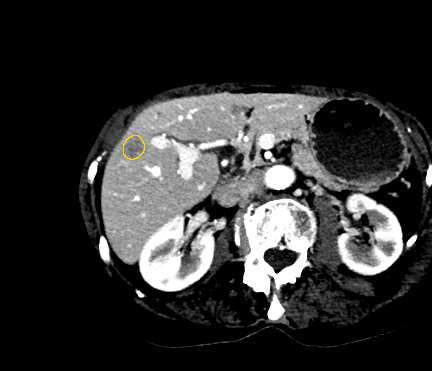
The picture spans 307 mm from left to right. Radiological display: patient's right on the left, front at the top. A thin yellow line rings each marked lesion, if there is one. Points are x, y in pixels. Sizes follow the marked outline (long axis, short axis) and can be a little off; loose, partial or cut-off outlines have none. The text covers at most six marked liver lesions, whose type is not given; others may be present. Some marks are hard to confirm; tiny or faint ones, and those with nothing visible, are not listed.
CT of the upper abdomen, portal venous phase, transverse slice, liver window, W 180 L 100.
Findings: There is a rounded hypoattenuating lesion in the right lobe, measuring about 1.7 x 1.4 cm. Its attenuation is about 95 HU; the adjacent liver is about 125 HU.
Summary: Rounded hypoattenuating lesion in the right lobe, up to 1.7 cm here.